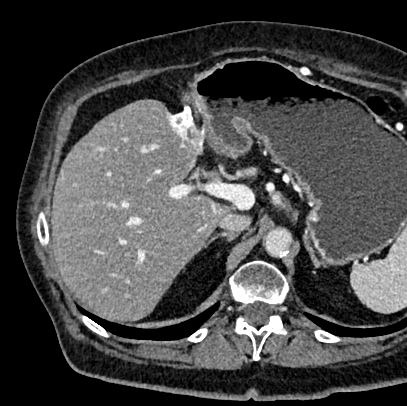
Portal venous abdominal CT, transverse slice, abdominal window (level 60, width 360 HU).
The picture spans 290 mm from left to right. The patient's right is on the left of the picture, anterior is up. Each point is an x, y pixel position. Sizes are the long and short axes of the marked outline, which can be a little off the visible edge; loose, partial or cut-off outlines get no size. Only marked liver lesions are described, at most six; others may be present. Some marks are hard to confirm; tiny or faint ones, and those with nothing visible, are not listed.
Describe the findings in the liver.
A hyperattenuating focal lesion is seen in the liver.
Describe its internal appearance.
Its attenuation is about 180 HU; the adjacent liver is about 105 HU. It contains markedly hyperattenuating material (over 300 HU).
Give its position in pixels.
Location on the image: (183, 123).